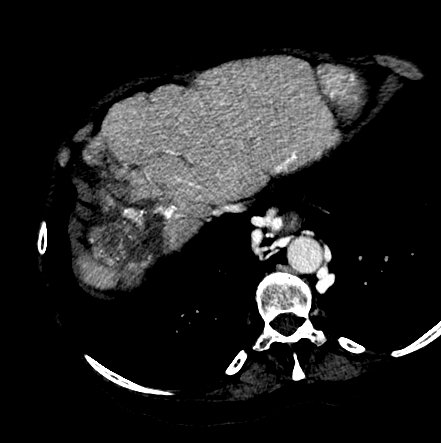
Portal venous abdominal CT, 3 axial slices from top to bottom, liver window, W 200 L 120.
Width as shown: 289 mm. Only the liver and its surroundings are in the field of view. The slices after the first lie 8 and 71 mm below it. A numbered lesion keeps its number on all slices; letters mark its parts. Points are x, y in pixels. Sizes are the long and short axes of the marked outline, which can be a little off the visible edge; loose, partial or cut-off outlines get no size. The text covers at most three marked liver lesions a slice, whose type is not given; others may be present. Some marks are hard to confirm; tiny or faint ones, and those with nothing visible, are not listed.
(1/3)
(1) Hypoattenuating lesion in the right hepatic lobe. It is hypoattenuating to the liver parenchyma by about 40 HU (75 versus 115 HU). It shows heterogeneous contrast enhancement, from about 40 to 115 HU. It lies at (117, 242).
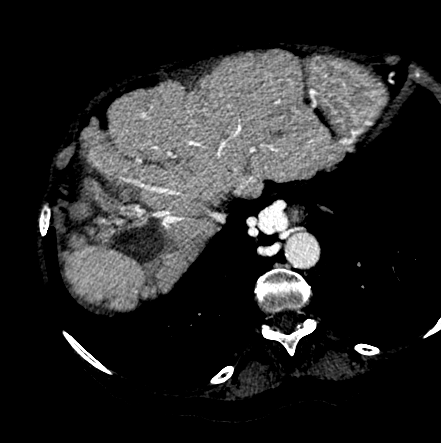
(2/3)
(1) A hypoattenuating lesion is seen in the right liver lobe. Its attenuation is about 55 HU; the adjacent liver is about 120 HU. It enhances only in part, measuring from about 35 to 120 HU. Location on the image: (142, 244).
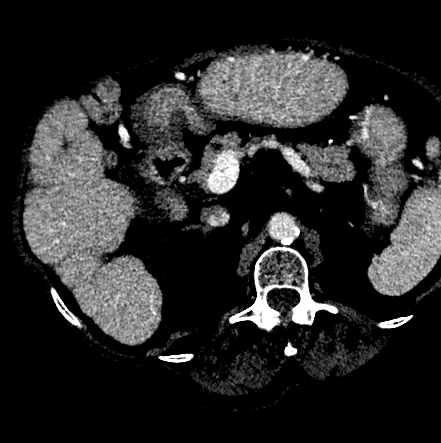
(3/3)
(2) Hypoattenuating focal lesion in the right lobe, about 6 mm. At this size it is too small to characterize. It lies at (65, 145).
Impression: The scan holds two marked liver lesions in the right lobe.